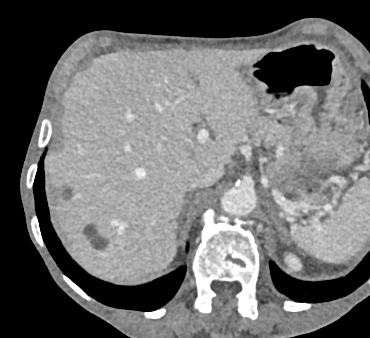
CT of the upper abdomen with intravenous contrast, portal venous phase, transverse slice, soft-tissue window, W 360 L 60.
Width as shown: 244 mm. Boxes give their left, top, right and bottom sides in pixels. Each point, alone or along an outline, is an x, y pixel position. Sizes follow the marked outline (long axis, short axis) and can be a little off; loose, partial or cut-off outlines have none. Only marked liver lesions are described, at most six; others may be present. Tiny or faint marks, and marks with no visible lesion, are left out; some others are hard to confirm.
Description: This slice shows two marked liver lesions. (1) Hypoattenuating lesion, 1.9 x 1.0 cm, in the right hepatic lobe, toward the back, outline (91, 224) (94, 225) (98, 233) (106, 239) (106, 245) (101, 249) (96, 248) (84, 233) (84, 228). (2) Round hypoattenuating, poorly enhancing lesion, 1.0 x 1.0 cm, in the right hepatic lobe, within left=58, top=186, right=73, bottom=199. Lesion 1 is hypoattenuating to the liver parenchyma by about 95 HU (30 versus 125 HU). It is well circumscribed.
Conclusion: Two liver lesions in the right lobe, the largest 1.9 cm on this slice.